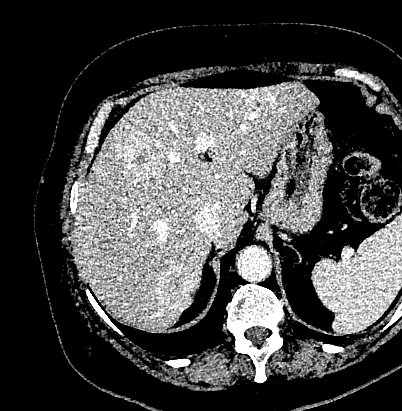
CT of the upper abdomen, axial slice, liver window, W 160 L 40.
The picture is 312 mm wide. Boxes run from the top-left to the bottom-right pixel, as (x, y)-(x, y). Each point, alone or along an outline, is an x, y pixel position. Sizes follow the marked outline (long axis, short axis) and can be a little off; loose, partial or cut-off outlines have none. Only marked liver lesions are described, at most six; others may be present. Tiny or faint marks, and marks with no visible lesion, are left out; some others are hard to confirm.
Findings: There is a hypoattenuating lesion in the right lobe. This slice passes near its lower end. It lies at (141, 159).
Impression: Hypoattenuating lesion in the right lobe.